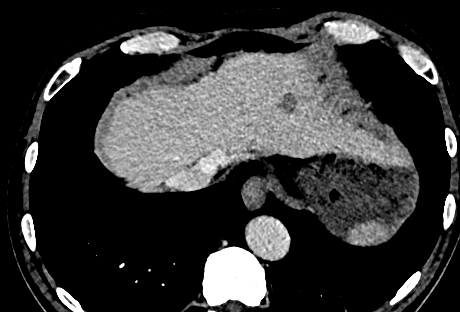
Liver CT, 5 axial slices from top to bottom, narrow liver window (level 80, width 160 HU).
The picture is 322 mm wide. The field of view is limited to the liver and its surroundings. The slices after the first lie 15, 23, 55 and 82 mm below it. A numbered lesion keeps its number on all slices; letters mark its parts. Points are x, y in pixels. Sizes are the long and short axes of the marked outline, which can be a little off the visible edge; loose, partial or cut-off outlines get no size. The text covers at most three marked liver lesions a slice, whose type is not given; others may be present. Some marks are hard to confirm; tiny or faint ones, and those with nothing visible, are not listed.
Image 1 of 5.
(1) This slice shows a hypoattenuating focal lesion in the left liver lobe, about 1.4 x 1.2 cm. It is hypoattenuating to the liver parenchyma by about 35 HU (65 versus 100 HU). Position: (288, 102).
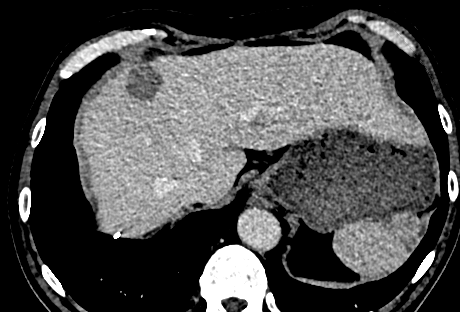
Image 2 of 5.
(2) Round hypoattenuating focal lesion in the liver, about 2.7 x 2.6 cm. It is hypoattenuating to the liver parenchyma by about 40 HU (60 versus 100 HU).
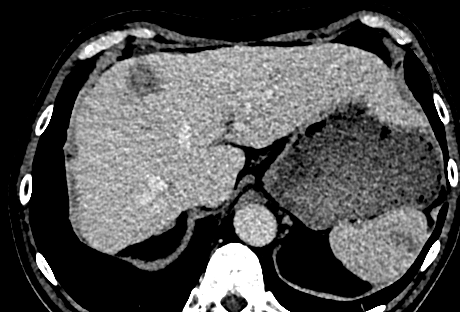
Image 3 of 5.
(2) There is a hypoattenuating focal lesion in the liver, measuring about 2.6 x 2.2 cm. Its attenuation is about 65 HU; the adjacent liver is about 105 HU.
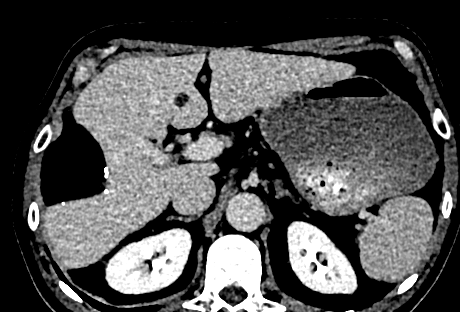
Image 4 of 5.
(3) This slice shows a rounded hypoattenuating lesion in the liver, about 1.0 x 0.9 cm. Its attenuation is about 15 HU; the adjacent liver is about 105 HU. Its margin is well defined. Position: (181, 99).
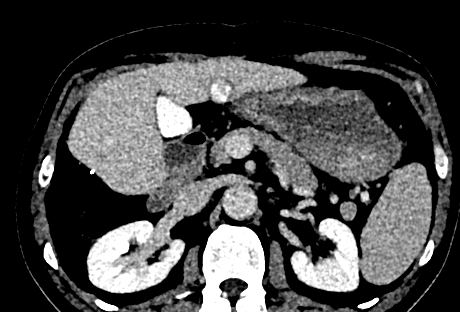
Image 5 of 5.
(4) This slice shows a rounded hyperattenuating focal lesion in the left lobe, subcapsular, about 1.6 x 1.5 cm. It is hyperattenuating to the liver parenchyma by about 35 HU (135 versus 100 HU).
IMPRESSION: Four liver lesions are marked in the scan. The largest spans 27 mm transverse, 29 mm anteroposterior and 32 mm craniocaudal, volume about 12 mL. Together the marked lesions hold about 15 mL.